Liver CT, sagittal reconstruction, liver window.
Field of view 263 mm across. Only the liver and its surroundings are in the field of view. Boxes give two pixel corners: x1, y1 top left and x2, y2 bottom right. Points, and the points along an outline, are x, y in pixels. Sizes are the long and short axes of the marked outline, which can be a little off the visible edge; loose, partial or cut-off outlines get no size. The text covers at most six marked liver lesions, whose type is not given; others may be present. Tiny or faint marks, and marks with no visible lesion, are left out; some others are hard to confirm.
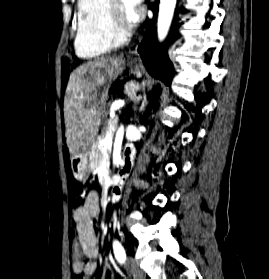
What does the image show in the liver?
There is a lobulated hypoattenuating lesion mostly in the left hepatic lobe.
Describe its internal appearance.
It measures about 85 HU against about 105 HU in the liver around it. Its outline is notched, as when neighboring lesions touch.
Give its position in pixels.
Position: (92, 93).